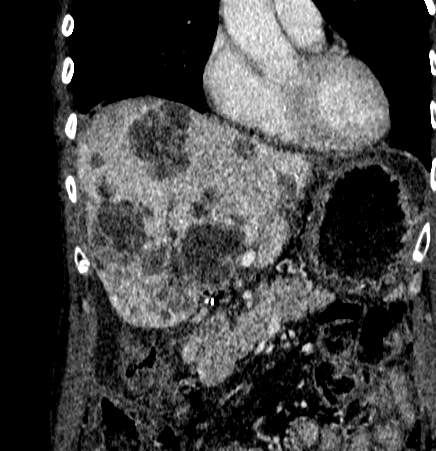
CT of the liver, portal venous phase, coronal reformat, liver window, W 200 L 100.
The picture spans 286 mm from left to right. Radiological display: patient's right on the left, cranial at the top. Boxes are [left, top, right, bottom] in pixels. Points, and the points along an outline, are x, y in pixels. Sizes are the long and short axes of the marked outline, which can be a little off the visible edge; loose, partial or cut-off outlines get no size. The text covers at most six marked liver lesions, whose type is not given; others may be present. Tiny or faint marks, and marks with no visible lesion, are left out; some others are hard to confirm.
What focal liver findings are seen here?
There are five marked areas on this plane; they are parts of four liver lesions. (1a) Large hypoattenuating part in the liver, at (208, 254). (1b) 52 by 43 mm hypoattenuating part in the liver, subcapsular, outline 165,102 184,105 190,111 185,143 185,150 190,162 186,170 181,173 165,179 156,179 141,162 132,156 127,130 132,120 144,111 155,110. (2) Round hypoattenuating lesion, 15 by 15 mm, in the liver, outline 241,137 251,140 255,145 254,153 248,159 240,159 235,156 233,151 234,143. (3) 10 by 9 mm round hypoattenuating focal lesion in the right lobe, outline 95,154 101,154 103,157 103,162 99,167 94,167 91,162 91,158. (4) Hypoattenuating focal lesion, in the left liver lobe, at (291, 188).
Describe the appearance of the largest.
Part 1a is hypoattenuating to the liver parenchyma by about 55 HU (60 versus 115 HU). It enhances only in part, measuring from about 30 to 105 HU. Its outline is notched, as when neighboring lesions touch.